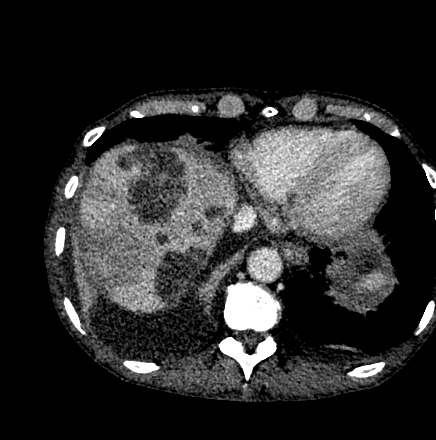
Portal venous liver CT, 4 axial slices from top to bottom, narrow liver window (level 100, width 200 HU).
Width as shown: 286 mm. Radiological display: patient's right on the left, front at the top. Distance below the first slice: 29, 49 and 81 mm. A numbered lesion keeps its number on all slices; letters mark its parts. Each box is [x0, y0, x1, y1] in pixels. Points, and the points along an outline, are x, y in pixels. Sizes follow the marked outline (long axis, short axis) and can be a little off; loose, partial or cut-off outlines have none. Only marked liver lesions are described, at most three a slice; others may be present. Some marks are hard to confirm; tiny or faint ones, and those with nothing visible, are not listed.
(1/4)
This slice shows five marked areas, which belong to three liver lesions. (1a) 55 by 49 mm hypoattenuating, poorly enhancing part in the liver, within [117, 145, 187, 225]. (1b) Lobulated poorly enhancing, hypoattenuating part, mostly in the right hepatic lobe, at (188, 265). (2) Oval hypoattenuating, poorly enhancing lesion, 13 by 8 mm, in the liver, within [204, 206, 223, 219]. Part 1a measures about 55 HU against about 110 HU in the liver around it. It is well circumscribed.
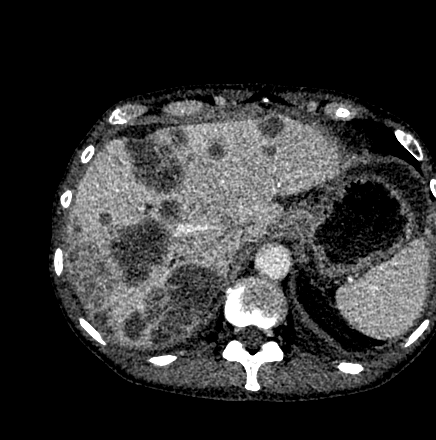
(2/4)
This slice shows at least eight marked areas, which belong to at least three liver lesions. (1a) Hypoattenuating part, 74 by 40 mm, mainly in the right lobe, within [123, 264, 223, 347]. (1b) Lobulated hypoattenuating, poorly enhancing part, 64 by 40 mm overall, mostly in the right hepatic lobe, outline 167,198 177,200 184,211 182,220 167,225 170,240 167,255 161,263 151,270 143,282 137,285 127,284 107,258 107,246 112,237 111,231 116,228 132,226 149,217 155,217 158,207. (1c) Hypoattenuating part, in the liver, at (155, 156). Part 1a is hypoattenuating to the liver parenchyma by about 55 HU (55 versus 110 HU). It is partially enhancing, ranging from about 30 to 90 HU.
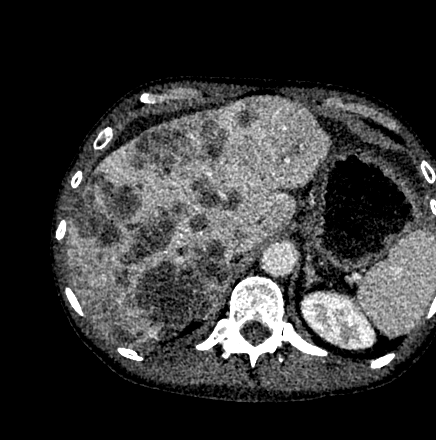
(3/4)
There are at least six marked areas on this slice; they are parts of at least two liver lesions. (1a) Large lobulated hypoattenuating part, mainly in the right lobe, at (167, 297). (1b) Large hypoattenuating part in the liver, at (166, 146). (1c) Lobulated hypoattenuating part, 49 by 47 mm overall, in the right lobe, within [70, 175, 139, 247]. Part 1a measures about 55 HU against about 100 HU in the liver around it. It enhances only in part, measuring from about 25 to 100 HU.
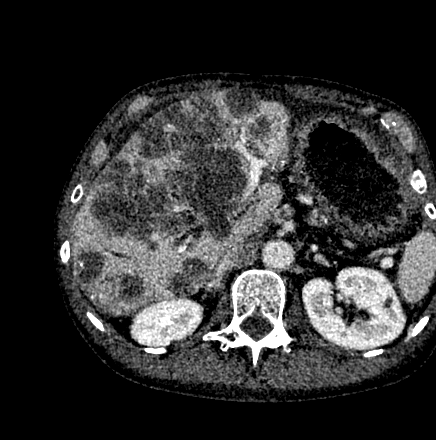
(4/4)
This slice shows five marked areas, which belong to two liver lesions. (1a) Hypoattenuating part, 112 by 86 mm overall, in the liver, within [90, 98, 247, 249]. (1b) Hypoattenuating, poorly enhancing part in the left hepatic lobe, 41 by 22 mm overall, outline 230,86 237,93 255,93 258,100 257,113 265,116 270,124 269,131 264,137 257,138 251,135 249,132 249,125 252,118 250,116 235,117 227,111 224,105 224,92. (1c) Oval hypoattenuating part, 31 by 20 mm, mainly in the right lobe, within [168, 258, 212, 296]. Part 1a is hypoattenuating to the liver parenchyma by about 55 HU (55 versus 110 HU). It is partially enhancing, ranging from about 30 to 95 HU.
Conclusion: Marked liver lesions in both lobes, with areas that join one another between slices.